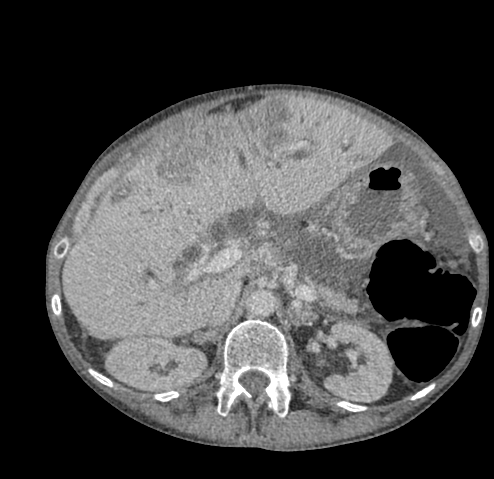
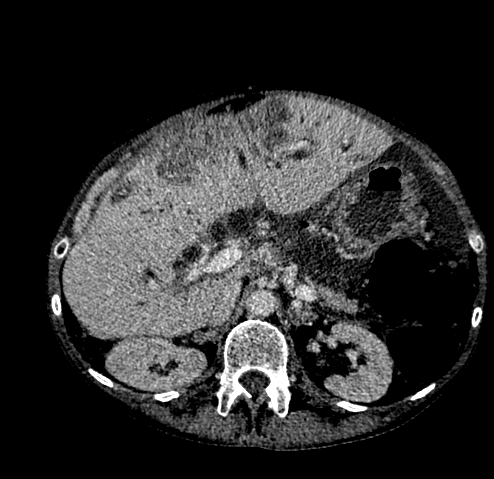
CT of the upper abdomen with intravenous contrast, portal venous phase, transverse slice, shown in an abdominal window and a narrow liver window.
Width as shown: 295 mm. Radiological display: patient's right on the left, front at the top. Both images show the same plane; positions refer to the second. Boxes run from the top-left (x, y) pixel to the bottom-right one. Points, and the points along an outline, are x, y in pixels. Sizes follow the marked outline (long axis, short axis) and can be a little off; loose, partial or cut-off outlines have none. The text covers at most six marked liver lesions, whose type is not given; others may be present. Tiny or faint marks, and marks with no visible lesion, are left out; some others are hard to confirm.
{"findings": "Two focal liver lesions are marked on this slice. (1) Large hypoattenuating lesion, mainly in the left lobe, at (183, 150). (2) 1.7 x 1.2 cm poorly enhancing, hypoattenuating focal lesion in the right lobe, outline 120,180 131,181 133,183 133,189 126,199 114,203 110,199 111,190 114,184.", "appearance": "Lesion 1 measures about 70 HU against about 100 HU in the liver around it. It could be a cluster of lesions or two adjacent lesions that have merged.", "impression": "Multiple liver lesions in both lobes."}